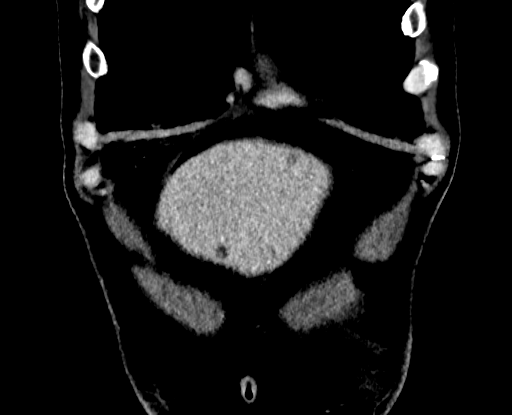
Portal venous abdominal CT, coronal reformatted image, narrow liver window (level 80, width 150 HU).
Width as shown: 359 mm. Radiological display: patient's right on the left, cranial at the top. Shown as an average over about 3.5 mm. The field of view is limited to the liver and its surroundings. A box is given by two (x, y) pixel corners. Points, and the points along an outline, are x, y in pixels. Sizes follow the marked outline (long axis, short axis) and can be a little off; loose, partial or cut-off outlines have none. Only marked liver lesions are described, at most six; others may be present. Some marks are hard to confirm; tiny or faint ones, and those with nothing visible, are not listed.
Description: At least two marked liver lesions are seen on this plane. (1) Round poorly enhancing, hypoattenuating focal lesion, 10 by 8 mm, in the left lobe, within (216, 245)-(227, 257). (2) Hypoattenuating lesion, 8 mm, in the left lobe, within (288, 154)-(297, 163). Lesion 2 is too small to characterize. Lesion 1 is hypoattenuating to the liver parenchyma by about 50 HU (45 versus 95 HU).
IMPRESSION: Multiple liver lesions in the left lobe, up to 1.0 cm here.